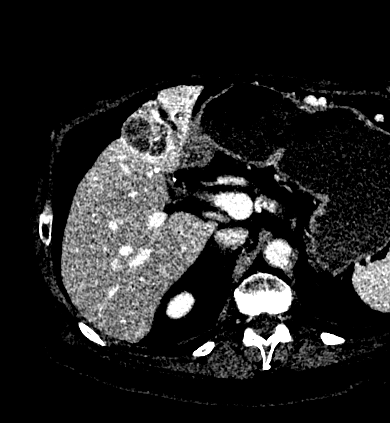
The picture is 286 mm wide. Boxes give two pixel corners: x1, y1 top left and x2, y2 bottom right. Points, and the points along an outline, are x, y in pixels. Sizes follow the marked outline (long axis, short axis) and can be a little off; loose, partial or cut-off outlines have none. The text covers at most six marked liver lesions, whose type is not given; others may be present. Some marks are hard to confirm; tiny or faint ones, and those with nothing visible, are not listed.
Portal venous CT of the liver, transverse slice, liver window.
Description: A round hypoattenuating lesion is seen in the liver; it measures about 35 x 30 mm on this slice. Its attenuation is about 70 HU; the adjacent liver is about 120 HU. It enhances only in part, measuring from about 35 to 130 HU. Location on the image: x1=123 y1=109 x2=166 y2=155.
IMPRESSION: Round hypoattenuating lesion in the liver, 3.5 cm on this slice.